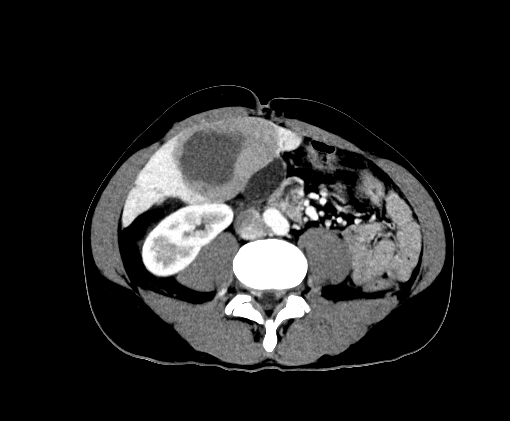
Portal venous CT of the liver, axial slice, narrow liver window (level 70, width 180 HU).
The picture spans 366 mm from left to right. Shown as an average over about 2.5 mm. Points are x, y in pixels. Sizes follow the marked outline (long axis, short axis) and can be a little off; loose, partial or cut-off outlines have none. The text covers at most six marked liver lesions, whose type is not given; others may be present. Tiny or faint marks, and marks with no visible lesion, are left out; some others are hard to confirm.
There is a large hypoattenuating, poorly enhancing mass lesion in the liver. It is hypoattenuating to the liver parenchyma by about 35 HU (50 versus 85 HU). Position: (208, 158).